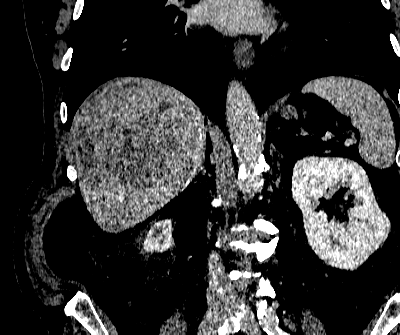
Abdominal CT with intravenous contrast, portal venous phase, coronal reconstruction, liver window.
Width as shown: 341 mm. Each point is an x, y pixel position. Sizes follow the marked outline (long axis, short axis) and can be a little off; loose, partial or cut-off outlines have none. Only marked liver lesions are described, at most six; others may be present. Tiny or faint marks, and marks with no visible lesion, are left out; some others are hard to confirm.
- Findings: There is a large slightly hypoattenuating mass in the right liver lobe.
- Appearance: It measures about 75 HU against about 90 HU in the liver around it.
- Position: It lies at (131, 140).
- Impression: Large slightly hypoattenuating mass in the right liver lobe on this plane.